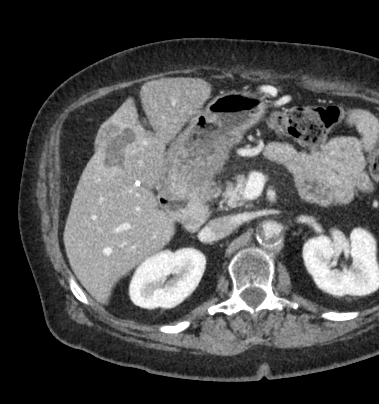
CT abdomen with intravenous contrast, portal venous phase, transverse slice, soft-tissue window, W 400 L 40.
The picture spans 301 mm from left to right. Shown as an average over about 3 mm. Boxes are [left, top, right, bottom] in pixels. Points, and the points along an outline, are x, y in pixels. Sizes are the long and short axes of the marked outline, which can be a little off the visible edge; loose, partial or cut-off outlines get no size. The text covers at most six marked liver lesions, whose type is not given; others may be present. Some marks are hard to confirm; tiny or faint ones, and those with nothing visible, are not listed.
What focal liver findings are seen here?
There is a hypoattenuating mass in the right liver lobe, anteriorly, subcapsular, measuring about 35 by 26 mm.
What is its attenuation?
It is hypoattenuating to the liver parenchyma by about 55 HU (55 versus 110 HU). It enhances only in part, measuring from about 35 to 95 HU.
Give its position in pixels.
Its outline runs through 107,123 112,123 122,129 129,128 133,131 135,135 134,140 125,149 123,161 119,164 111,166 108,166 104,163 104,153 98,144 99,132 102,126.